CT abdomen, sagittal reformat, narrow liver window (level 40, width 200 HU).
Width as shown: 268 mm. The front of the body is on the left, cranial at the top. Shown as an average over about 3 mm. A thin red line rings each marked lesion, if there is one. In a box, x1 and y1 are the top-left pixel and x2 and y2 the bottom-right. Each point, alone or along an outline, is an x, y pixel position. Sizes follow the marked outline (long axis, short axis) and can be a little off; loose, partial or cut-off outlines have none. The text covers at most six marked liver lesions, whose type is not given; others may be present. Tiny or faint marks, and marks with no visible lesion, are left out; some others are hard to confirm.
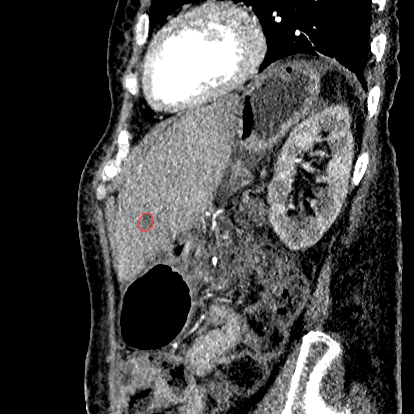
This plane shows a focal lesion in the left lobe, about 1.1 x 0.9 cm.